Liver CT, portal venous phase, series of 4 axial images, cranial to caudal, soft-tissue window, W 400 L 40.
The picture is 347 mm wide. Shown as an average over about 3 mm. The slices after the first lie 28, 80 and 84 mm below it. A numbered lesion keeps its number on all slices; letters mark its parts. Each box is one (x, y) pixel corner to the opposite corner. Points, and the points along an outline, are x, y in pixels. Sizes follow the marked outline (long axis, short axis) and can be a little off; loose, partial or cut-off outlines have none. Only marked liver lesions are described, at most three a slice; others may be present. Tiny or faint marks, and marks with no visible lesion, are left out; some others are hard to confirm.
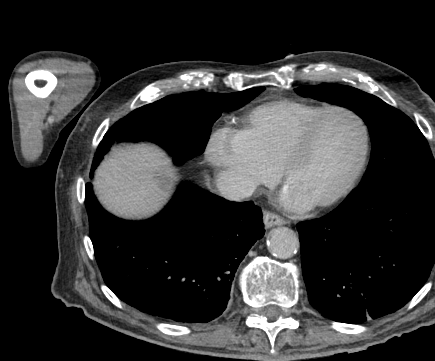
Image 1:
(1) A hypoattenuating, poorly enhancing lesion is seen in the right liver lobe; it measures about 17 by 13 mm on this slice. It is hypoattenuating to the liver parenchyma by about 35 HU (40 versus 75 HU). Location on the image: (153, 170) to (171, 189).
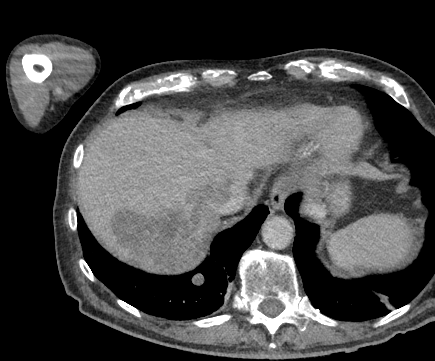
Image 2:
(2) This slice shows a large poorly enhancing, hypoattenuating mass mainly in the right lobe. It is hypoattenuating to the liver parenchyma by about 40 HU (40 versus 80 HU). It may consist of adjoining lesions. It lies at (170, 236).
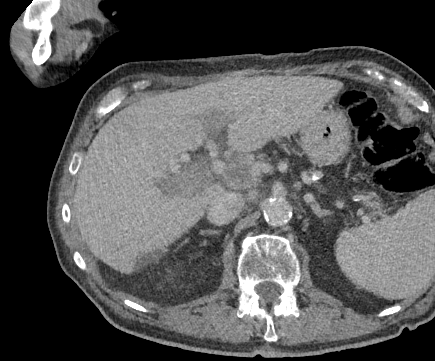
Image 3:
This slice shows two marked liver lesions. (3) Hypoattenuating, poorly enhancing mass lesion, in the liver, at (197, 177). (4) Hypoattenuating, poorly enhancing focal lesion in the liver, at (237, 171). It is larger on the slices above. Lesion 3's attenuation is about 50 HU; the adjacent liver is about 80 HU.
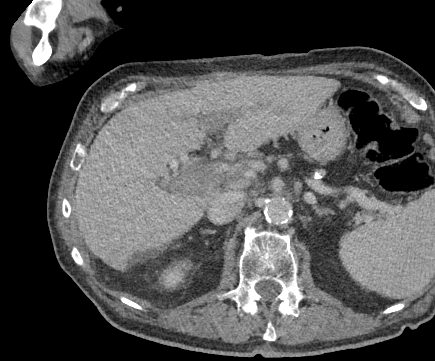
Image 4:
(3) There is a hypoattenuating mass in the liver. It measures about 50 HU against about 80 HU in the liver around it. Location on the image: (198, 178).
Conclusion: These slices show four marked liver lesions.